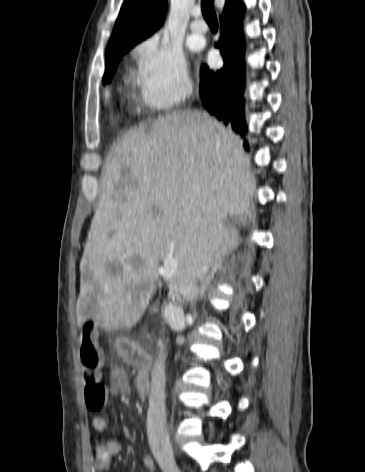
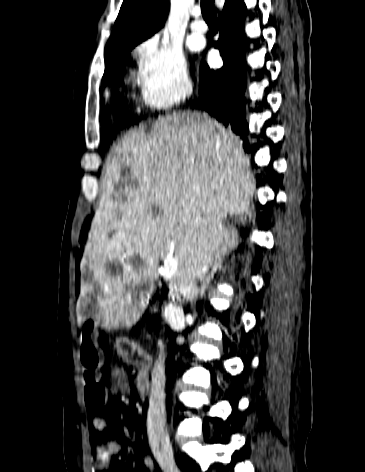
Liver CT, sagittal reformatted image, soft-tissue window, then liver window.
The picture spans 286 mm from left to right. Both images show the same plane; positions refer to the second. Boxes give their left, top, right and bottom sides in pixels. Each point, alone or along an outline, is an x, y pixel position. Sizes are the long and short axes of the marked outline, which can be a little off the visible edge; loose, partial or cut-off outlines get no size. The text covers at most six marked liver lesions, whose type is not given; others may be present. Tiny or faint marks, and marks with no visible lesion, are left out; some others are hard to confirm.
This plane shows at least nine marked areas, which belong to at least five liver lesions. (1a) Faintly hypoattenuating part, in the liver, at (129, 309). Only its margin lies in this plane. (2) Lobulated hypoattenuating lesion in the left hepatic lobe, subcapsular, 4.1 x 1.6 cm overall, within left=80, top=266, right=100, bottom=316. (3a) Lobulated hypoattenuating part, 3.3 x 1.8 cm overall, in the liver, within left=109, top=166, right=138, bottom=206. (1b) Round hypoattenuating part in the liver, at (114, 269). Only its margin lies in this plane. (4) 1.5 x 1.3 cm hypoattenuating focal lesion in the liver, within left=128, top=253, right=145, bottom=270. (5) 1.1 x 1.0 cm hypoattenuating lesion in the liver, within left=148, top=204, right=160, bottom=216. Part 1a is hypoattenuating to the liver parenchyma by about 15 HU (90 versus 105 HU). Its outline is notched, as when neighboring lesions touch.